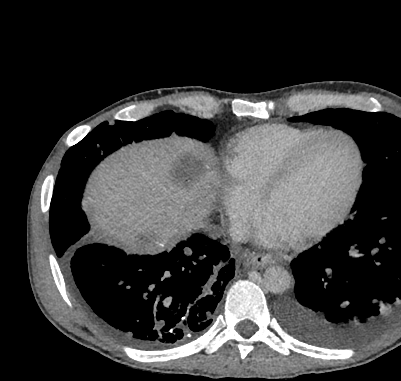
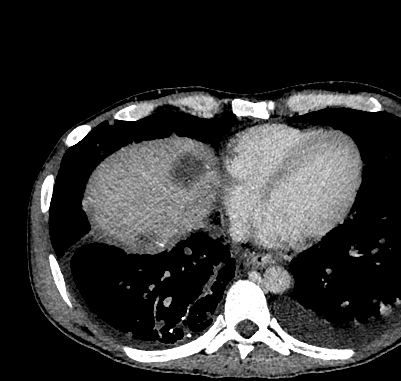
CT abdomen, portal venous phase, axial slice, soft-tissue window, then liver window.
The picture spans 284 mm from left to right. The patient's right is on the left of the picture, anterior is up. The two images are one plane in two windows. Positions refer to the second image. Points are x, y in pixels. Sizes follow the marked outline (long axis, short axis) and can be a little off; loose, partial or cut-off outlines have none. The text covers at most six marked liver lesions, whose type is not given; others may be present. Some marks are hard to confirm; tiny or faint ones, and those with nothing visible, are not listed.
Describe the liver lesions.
This slice shows two marked areas that join into one lesion outside it. (1a) Hypoattenuating, poorly enhancing part in the liver, at (188, 169). This slice passes near its upper end. (1b) Oval hypoattenuating part in the right liver lobe, toward the back, at (147, 240). This slice passes near its upper end.
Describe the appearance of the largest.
Part 1a measures about 35 HU against about 75 HU in the liver around it.